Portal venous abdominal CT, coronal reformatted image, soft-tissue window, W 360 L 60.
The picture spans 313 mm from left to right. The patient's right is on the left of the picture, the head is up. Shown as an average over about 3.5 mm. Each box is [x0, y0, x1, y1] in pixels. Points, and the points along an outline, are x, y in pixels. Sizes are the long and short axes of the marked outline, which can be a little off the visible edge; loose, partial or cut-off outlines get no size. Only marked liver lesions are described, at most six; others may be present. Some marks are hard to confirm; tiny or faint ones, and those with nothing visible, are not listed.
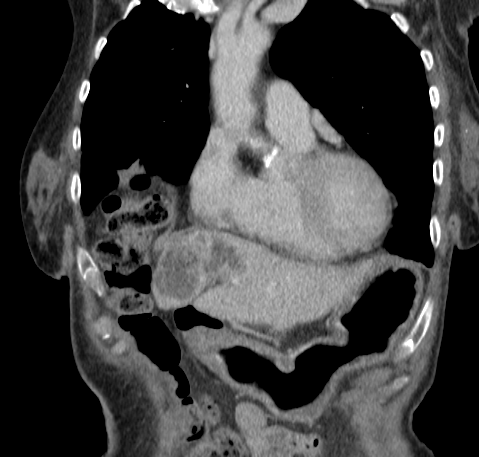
- Findings: Hypoattenuating mass in the liver, about 6.1 x 4.1 cm.
- Appearance: Its attenuation is about 50 HU; the adjacent liver is about 100 HU. It is partially enhancing, ranging from about 25 to 95 HU.
- Position: Its bounding box is [154, 234, 244, 300].
- Impression: Hypoattenuating mass in the liver, up to 6.1 cm here.